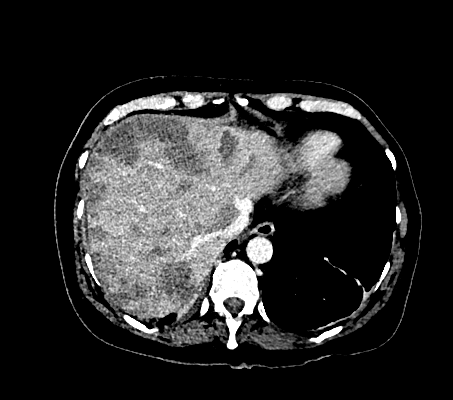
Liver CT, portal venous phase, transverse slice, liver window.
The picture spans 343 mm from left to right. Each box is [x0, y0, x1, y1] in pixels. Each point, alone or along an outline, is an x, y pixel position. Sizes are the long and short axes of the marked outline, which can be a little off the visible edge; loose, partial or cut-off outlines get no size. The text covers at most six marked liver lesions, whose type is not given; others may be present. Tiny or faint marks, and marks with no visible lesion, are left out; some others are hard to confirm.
On this image: There are at least five marked areas on this slice; they are parts of at least two liver lesions. (1a) Poorly enhancing, hypoattenuating part in the liver, 88 by 36 mm overall, within [95, 117, 209, 175]. (1b) Large lobulated slightly hypoattenuating part, mainly in the right lobe, at (172, 278). (1c) Ovoid poorly enhancing, hypoattenuating part, 25 by 14 mm, in the left hepatic lobe, within [219, 132, 237, 164]. (1d) 17 by 12 mm oval hypoattenuating part in the right liver lobe, within [86, 182, 104, 202]. (2) Hypoattenuating focal lesion in the liver, at (225, 214). Part 1a measures about 50 HU against about 80 HU in the liver around it. It could be a cluster of lesions or two adjacent lesions that have merged.
Impression: Multiple liver lesions in both lobes. All are hypoattenuating to the liver.